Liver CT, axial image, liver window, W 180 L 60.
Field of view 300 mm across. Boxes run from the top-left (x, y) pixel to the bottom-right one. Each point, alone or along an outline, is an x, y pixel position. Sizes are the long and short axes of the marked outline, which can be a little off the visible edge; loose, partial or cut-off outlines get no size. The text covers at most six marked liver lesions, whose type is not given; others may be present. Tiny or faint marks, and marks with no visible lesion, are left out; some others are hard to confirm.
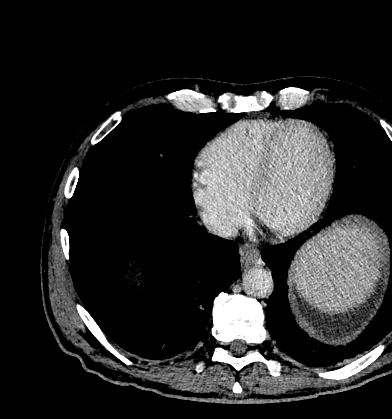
FINDINGS: No liver lesion is outlined on this slice.